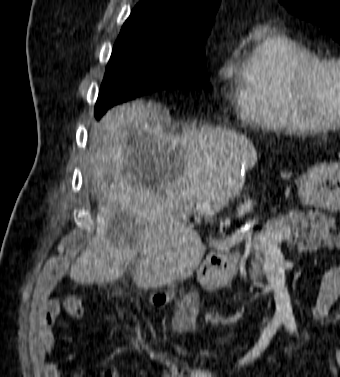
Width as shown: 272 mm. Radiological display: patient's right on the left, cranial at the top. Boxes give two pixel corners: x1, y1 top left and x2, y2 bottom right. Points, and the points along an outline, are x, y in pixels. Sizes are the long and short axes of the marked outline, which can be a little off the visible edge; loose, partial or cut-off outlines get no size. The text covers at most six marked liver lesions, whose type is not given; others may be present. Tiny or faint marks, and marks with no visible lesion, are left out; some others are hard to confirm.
Liver CT, coronal reformatted image, abdominal window (level 50, width 350 HU).
{"findings": "This plane shows three marked areas that join into one lesion outside it. (1a) Hypoattenuating part, 63 by 55 mm, mainly in the right lobe, within x1=119 y1=117 x2=186 y2=191. (1b) Round hypoattenuating part, 36 by 32 mm, in the right hepatic lobe, within x1=106 y1=207 x2=146 y2=249. (1c) Hypoattenuating part, in the right liver lobe, at (106, 177).", "appearance": "Part 1a measures about 20 HU against about 60 HU in the liver around it. Its attenuation is heterogeneous, from about -5 to 55 HU."}